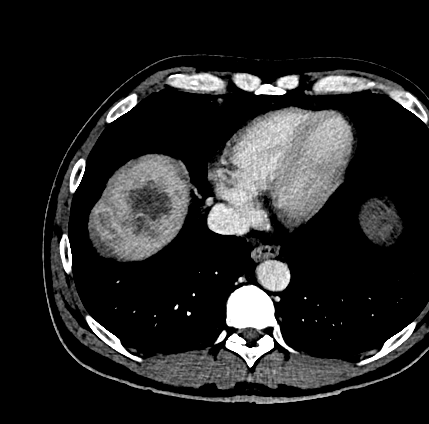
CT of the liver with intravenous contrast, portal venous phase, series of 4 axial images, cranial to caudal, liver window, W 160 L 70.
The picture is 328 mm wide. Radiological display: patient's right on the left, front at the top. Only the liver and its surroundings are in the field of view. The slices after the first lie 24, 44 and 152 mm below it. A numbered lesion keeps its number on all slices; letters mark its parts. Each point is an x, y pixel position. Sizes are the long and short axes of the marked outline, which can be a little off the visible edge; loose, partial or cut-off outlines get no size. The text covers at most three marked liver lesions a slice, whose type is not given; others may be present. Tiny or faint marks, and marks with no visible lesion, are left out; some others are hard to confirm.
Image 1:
(1) Oval poorly enhancing, hypoattenuating lesion mainly in the right lobe. It is larger on the slices below. Its attenuation is about 40 HU; the adjacent liver is about 85 HU. It lies at (151, 203).
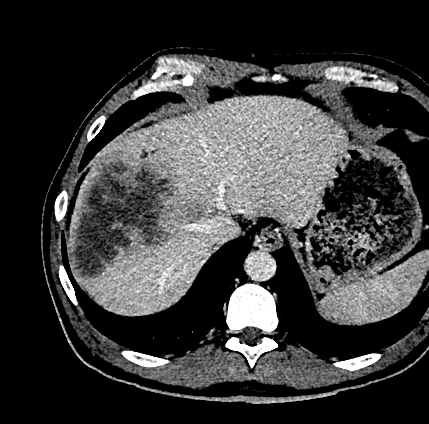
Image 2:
(1) This slice shows a large hypoattenuating mass mostly in the right hepatic lobe. It measures about 35 HU against about 90 HU in the liver around it. It enhances only in part, measuring from about 10 to 80 HU. Location on the image: (126, 205).
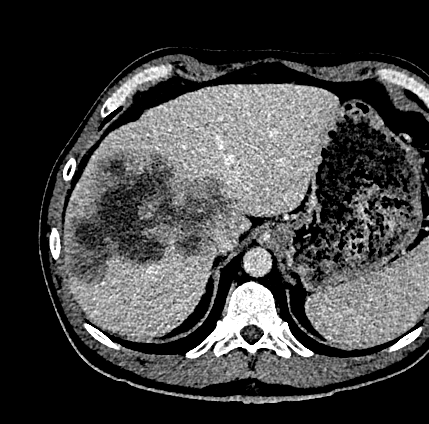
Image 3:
(1) There is a hypoattenuating lesion mainly in the right lobe, measuring about 14.0 x 8.8 cm overall. Its attenuation is about 45 HU; the adjacent liver is about 90 HU. It enhances only in part, measuring from about 10 to 80 HU.
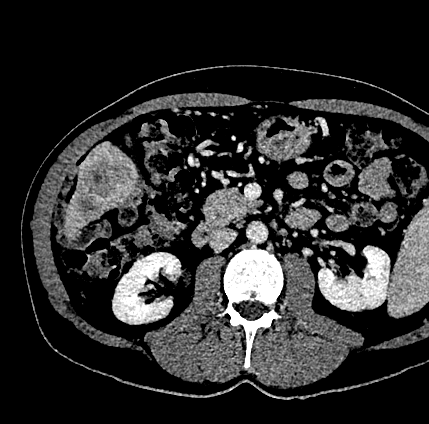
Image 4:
One marked liver lesion appears as two separate parts on this slice. (1a) Heterogeneously enhancing part, in the right hepatic lobe, at (107, 174). It is larger on the slices above. (1b) Poorly enhancing, hypoattenuating part, in the right lobe, at (86, 206). It is larger on the slices above.
Summary: Marked liver lesions in the right lobe, with areas that join one another between slices.